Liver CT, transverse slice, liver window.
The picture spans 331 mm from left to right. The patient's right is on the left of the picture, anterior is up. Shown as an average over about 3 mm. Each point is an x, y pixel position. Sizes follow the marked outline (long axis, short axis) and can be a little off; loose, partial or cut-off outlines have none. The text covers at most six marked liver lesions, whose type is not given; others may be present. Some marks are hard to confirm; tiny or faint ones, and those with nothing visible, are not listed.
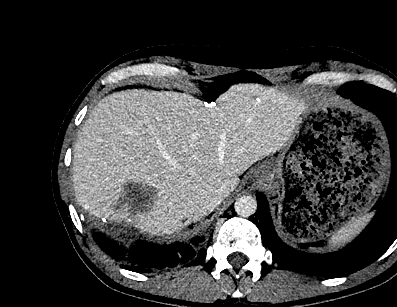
Ovoid hypoattenuating lesion in the right liver lobe, posteriorly, about 39 x 29 mm. It is hypoattenuating to the liver parenchyma by about 40 HU (50 versus 90 HU).